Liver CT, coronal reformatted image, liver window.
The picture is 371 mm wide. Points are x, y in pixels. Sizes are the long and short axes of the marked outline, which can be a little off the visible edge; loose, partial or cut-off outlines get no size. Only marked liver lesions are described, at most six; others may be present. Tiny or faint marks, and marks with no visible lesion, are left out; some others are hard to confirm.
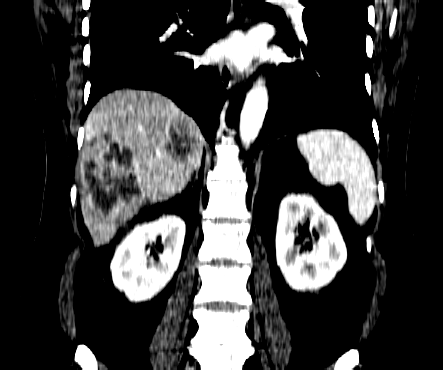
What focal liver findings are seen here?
Three marked liver lesions are seen on this plane. (1) Large lobulated hypoattenuating lesion in the right hepatic lobe, at (110, 183). (2) Hypoattenuating lesion, 32 by 26 mm, in the liver, at (181, 144). (3) Hypoattenuating lesion in the right lobe, at (92, 141). Only its margin lies in this plane.
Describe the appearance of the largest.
Lesion 1 measures about 40 HU against about 90 HU in the liver around it. It is heterogeneous, ranging from about 15 to 90 HU. It may consist of adjoining lesions.